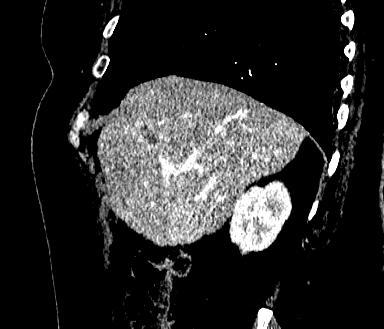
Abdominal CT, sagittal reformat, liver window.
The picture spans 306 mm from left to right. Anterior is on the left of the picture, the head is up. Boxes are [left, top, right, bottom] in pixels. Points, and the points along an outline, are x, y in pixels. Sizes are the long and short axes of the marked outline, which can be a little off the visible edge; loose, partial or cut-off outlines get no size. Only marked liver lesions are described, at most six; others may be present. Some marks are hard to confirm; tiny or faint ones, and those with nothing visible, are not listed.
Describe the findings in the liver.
Hypoattenuating focal lesion in the liver.
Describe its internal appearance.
It is hypoattenuating to the liver parenchyma by about 50 HU (30 versus 80 HU).
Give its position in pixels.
It lies at (151, 137).